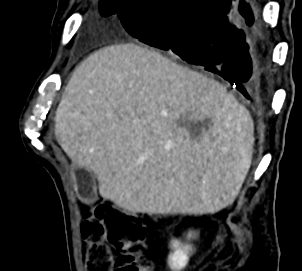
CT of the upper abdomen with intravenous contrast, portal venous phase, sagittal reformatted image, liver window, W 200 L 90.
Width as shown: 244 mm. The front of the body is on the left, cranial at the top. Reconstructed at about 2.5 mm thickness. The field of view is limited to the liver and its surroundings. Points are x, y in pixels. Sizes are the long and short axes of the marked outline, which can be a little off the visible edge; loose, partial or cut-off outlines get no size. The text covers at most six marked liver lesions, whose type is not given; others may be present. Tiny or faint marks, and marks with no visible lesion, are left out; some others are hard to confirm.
There is a hypoattenuating focal lesion in the right hepatic lobe. Its attenuation is about 70 HU; the adjacent liver is about 105 HU. Position: (196, 126).